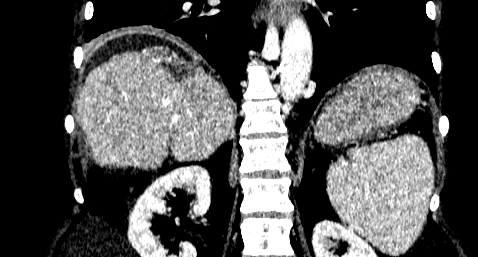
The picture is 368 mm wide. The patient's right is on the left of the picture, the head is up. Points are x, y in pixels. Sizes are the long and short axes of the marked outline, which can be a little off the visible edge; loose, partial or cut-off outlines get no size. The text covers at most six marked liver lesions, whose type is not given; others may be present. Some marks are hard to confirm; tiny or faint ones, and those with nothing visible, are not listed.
Portal venous liver CT, coronal reconstruction, narrow liver window (level 80, width 150 HU).
On this image: A lobulated hypoattenuating lesion is seen in the right hepatic lobe. It measures about 65 HU against about 100 HU in the liver around it. It is partially enhancing, ranging from about 30 to 95 HU. It could be a cluster of lesions or two adjacent lesions that have merged. Location on the image: (177, 67).
IMPRESSION: Lobulated hypoattenuating lesion in the right hepatic lobe.